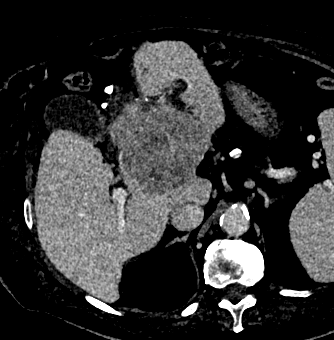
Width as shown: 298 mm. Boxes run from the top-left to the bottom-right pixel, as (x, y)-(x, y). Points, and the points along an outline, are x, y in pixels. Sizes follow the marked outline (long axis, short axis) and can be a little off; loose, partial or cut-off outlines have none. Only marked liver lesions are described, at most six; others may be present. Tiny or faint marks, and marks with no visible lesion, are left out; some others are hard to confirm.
Portal venous abdominal CT, axial slice, liver window.
Findings: Hypoattenuating lesion in the liver, about 8.8 x 8.3 cm. Its attenuation is about 80 HU; the adjacent liver is about 100 HU. Outline: (174, 98) (180, 99) (184, 103) (185, 108) (190, 113) (198, 117) (208, 132) (208, 146) (196, 165) (194, 175) (189, 182) (181, 187) (168, 189) (163, 193) (151, 193) (131, 179) (124, 169) (120, 159) (115, 130) (124, 114) (145, 108) (162, 100).
Impression: Hypoattenuating lesion in the liver, up to 8.8 cm here.